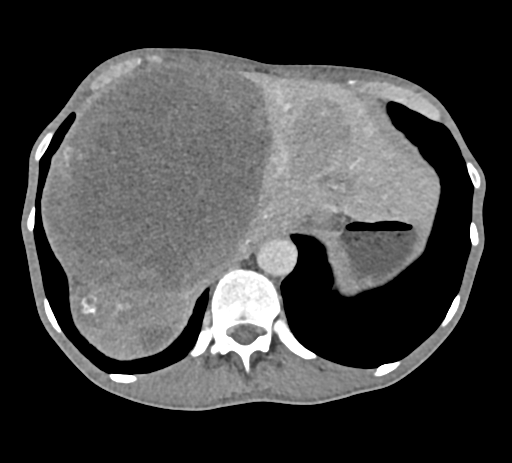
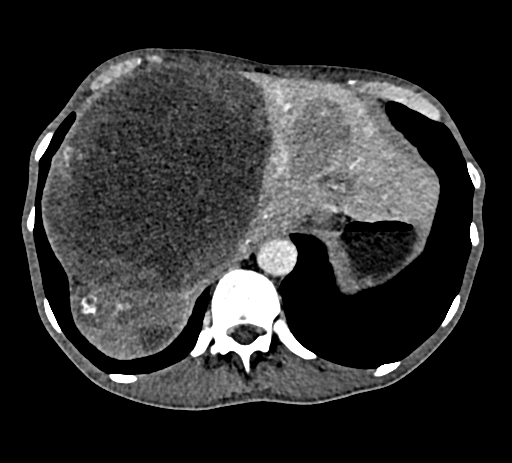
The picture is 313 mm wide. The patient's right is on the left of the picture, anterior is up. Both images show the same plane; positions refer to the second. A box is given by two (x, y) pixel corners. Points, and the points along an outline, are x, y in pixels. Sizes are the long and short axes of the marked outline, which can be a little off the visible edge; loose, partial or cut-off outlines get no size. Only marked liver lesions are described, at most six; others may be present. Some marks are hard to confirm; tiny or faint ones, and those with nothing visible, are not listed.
Abdominal CT, portal venous phase, axial image, soft-tissue window, then liver window.
Two marked liver lesions are seen on this slice. (1) Hypoattenuating lesion, 185 x 123 mm, in the liver, subcapsular, outline (177, 65) (215, 68) (239, 78) (253, 90) (258, 87) (272, 139) (269, 155) (246, 238) (205, 278) (181, 288) (185, 314) (175, 337) (150, 351) (116, 351) (99, 344) (76, 320) (72, 300) (76, 271) (61, 253) (51, 230) (48, 185) (66, 145) (111, 91) (136, 77). (2) Hypoattenuating lesion, 62 x 40 mm overall, in the left lobe, outline (320, 99) (330, 100) (339, 106) (351, 131) (351, 142) (340, 153) (334, 167) (352, 177) (354, 184) (351, 192) (347, 196) (339, 199) (331, 196) (314, 178) (300, 178) (294, 176) (290, 173) (288, 168) (289, 147) (287, 144) (287, 133) (289, 126) (299, 109) (310, 102). Lesion 1 measures about 40 HU against about 105 HU in the liver around it. It enhances only in part, measuring from about 20 to 75 HU.